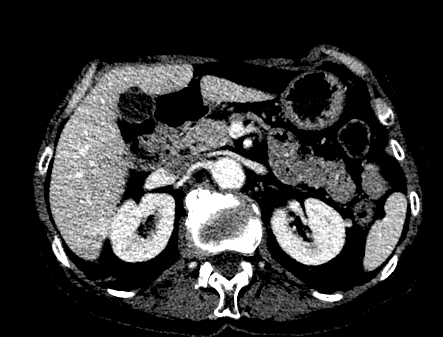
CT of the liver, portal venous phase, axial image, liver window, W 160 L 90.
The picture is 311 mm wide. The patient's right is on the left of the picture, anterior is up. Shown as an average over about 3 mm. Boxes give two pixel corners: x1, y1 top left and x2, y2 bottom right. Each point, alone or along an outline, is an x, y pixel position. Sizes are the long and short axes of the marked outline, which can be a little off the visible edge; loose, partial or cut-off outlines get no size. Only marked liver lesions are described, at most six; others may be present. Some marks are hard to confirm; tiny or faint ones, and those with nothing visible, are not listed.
Description: Slightly hyperattenuating focal lesion in the right hepatic lobe, toward the back. It is larger on the slices above. It measures about 135 HU against about 120 HU in the liver around it. Position: (99, 228).
Conclusion: Slightly hyperattenuating focal lesion in the right hepatic lobe on this slice.